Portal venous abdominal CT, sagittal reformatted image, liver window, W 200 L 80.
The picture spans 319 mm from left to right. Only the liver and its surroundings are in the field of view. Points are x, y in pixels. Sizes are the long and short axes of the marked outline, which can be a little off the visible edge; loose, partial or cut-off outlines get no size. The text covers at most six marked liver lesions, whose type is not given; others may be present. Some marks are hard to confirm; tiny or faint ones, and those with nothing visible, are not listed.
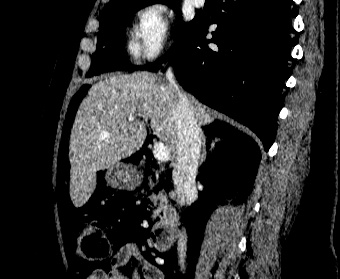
Description: Poorly enhancing, hypoattenuating lesion in the liver, about 10 x 9 mm. It is hypoattenuating to the liver parenchyma by about 40 HU (60 versus 100 HU). Position: (161, 81).
IMPRESSION: Poorly enhancing, hypoattenuating lesion in the liver, 1.0 cm on this plane.